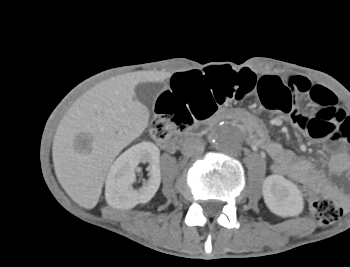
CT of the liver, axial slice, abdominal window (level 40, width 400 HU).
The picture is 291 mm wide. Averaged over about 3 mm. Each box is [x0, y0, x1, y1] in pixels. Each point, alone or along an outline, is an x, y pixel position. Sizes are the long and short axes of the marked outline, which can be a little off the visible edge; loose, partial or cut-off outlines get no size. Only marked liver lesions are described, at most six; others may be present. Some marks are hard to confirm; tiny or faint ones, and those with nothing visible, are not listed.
{"findings": "There is a hypoattenuating focal lesion in the right hepatic lobe, measuring about 2.0 x 1.9 cm.", "appearance": "It is hypoattenuating to the liver parenchyma by about 45 HU (55 versus 100 HU).", "position": "Its outline runs through 80,132 86,132 93,136 92,149 89,153 80,153 74,149 73,146 74,137 76,134.", "impression": "Hypoattenuating focal lesion in the right hepatic lobe, up to 2.0 cm here."}